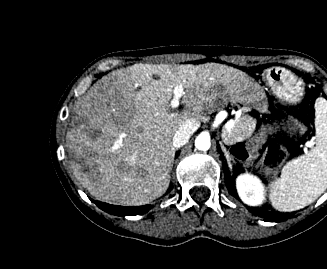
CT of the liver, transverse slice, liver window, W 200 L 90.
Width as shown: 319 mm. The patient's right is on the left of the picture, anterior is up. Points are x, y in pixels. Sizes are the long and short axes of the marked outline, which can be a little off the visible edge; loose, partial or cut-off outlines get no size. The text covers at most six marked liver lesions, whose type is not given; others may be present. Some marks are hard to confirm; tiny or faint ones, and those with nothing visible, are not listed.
Findings: This slice shows at least eight marked areas, which belong to at least six liver lesions. (1a) 5.0 x 3.8 cm oval faintly hypoattenuating part in the right liver lobe, at (110, 104). (2) Hypoattenuating lesion, in the liver, at (202, 99). (1b) Hypoattenuating part in the right hepatic lobe, at (86, 157). (1c) Hypoattenuating part, in the right lobe, at (82, 123). (3) Hypoattenuating lesion, 1.4 x 1.0 cm, in the right hepatic lobe, toward the back, at (123, 167). (4) 1.1 x 0.9 cm hypoattenuating focal lesion in the right hepatic lobe, posteriorly, at (140, 171). Part 1a's attenuation is about 90 HU; the adjacent liver is about 105 HU.
Summary: Multiple liver lesions. All are hypoattenuating to the liver.